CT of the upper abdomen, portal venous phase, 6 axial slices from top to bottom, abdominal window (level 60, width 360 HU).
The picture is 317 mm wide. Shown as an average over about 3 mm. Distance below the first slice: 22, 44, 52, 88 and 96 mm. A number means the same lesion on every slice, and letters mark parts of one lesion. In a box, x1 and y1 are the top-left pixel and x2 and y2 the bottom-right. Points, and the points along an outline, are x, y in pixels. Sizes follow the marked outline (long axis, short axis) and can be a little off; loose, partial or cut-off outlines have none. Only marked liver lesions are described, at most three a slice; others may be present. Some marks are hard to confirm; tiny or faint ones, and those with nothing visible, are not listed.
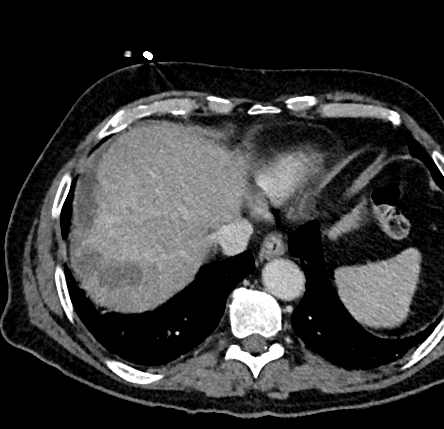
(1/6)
(1) There is a poorly enhancing, hypoattenuating mass in the right hepatic lobe, measuring about 5.1 x 2.1 cm. It is hypoattenuating to the liver parenchyma by about 40 HU (40 versus 80 HU). Position: x1=74 y1=247 x2=142 y2=289.
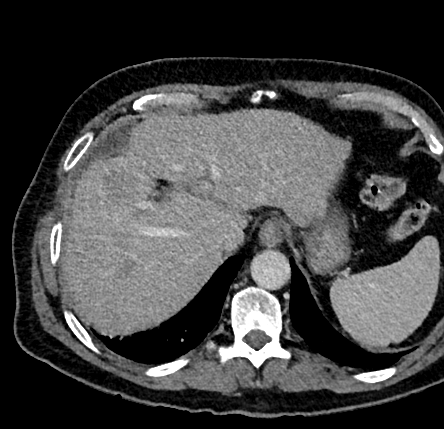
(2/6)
Two focal liver lesions are marked on this slice. (2) 2.7 x 2.3 cm mildly hypoattenuating lesion in the right hepatic lobe, within x1=103 y1=171 x2=137 y2=203. (3) Poorly enhancing, hypoattenuating lesion, in the right lobe, at (127, 267). This slice passes near its upper end. Lesion 2 is hypoattenuating to the liver parenchyma by about 15 HU (70 versus 85 HU).
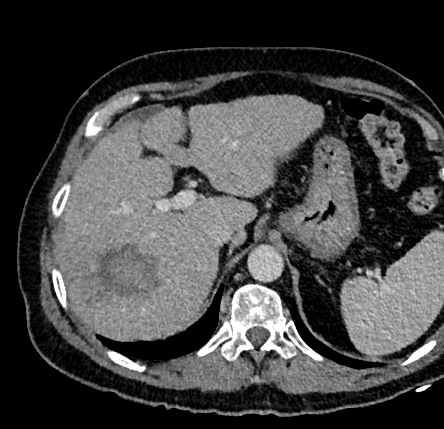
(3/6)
(3) A poorly enhancing, hypoattenuating mass lesion is seen in the right liver lobe, posteriorly; it measures about 5.8 x 4.2 cm on this slice. It measures about 45 HU against about 80 HU in the liver around it. Its bounding box is x1=84 y1=244 x2=160 y2=301.
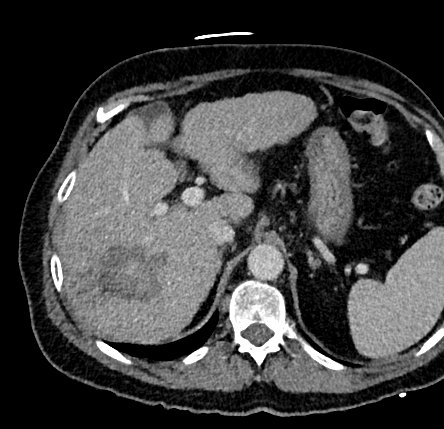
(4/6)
(3) Large hypoattenuating lesion in the right lobe. It is hypoattenuating to the liver parenchyma by about 35 HU (50 versus 85 HU). It is partially enhancing, ranging from about 15 to 80 HU. It lies at (128, 272).
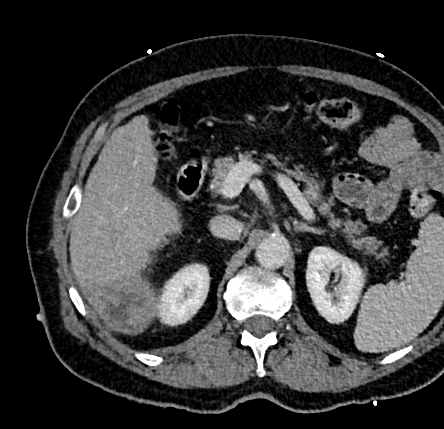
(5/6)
(3) A hypoattenuating mass is seen in the right hepatic lobe, toward the back. It measures about 45 HU against about 75 HU in the liver around it. It is partially enhancing, ranging from about 10 to 70 HU. Location on the image: (121, 304).
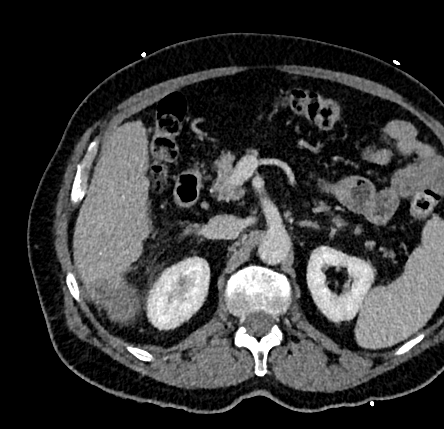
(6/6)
(3) There is a poorly enhancing, hypoattenuating lesion in the right hepatic lobe, posteriorly. It is larger on the slices above. Its attenuation is about 45 HU; the adjacent liver is about 85 HU. Location on the image: (114, 297).
Conclusion: These slices show three marked liver lesions in the right lobe.